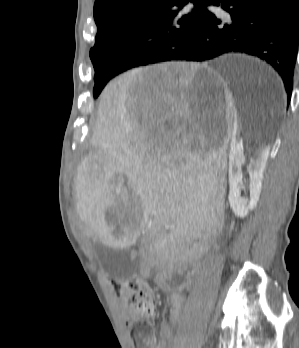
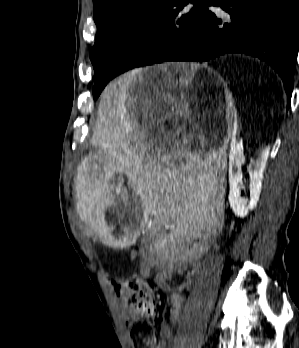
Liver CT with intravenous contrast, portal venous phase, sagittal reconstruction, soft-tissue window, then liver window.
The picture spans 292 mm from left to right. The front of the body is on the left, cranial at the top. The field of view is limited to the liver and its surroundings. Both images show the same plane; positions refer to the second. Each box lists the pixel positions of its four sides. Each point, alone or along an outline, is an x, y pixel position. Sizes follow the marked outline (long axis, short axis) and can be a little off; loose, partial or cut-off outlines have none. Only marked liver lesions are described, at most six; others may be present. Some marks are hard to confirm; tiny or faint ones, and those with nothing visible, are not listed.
At least two marked liver lesions are seen on this plane. (1) Rounded hypoattenuating lesion, 115 by 108 mm, mainly in the right lobe, abutting the liver capsule, outline (175, 59) (197, 59) (202, 68) (218, 76) (231, 100) (227, 134) (218, 149) (206, 157) (191, 157) (181, 167) (170, 169) (163, 165) (145, 165) (128, 140) (131, 125) (126, 116) (126, 90) (141, 70) (165, 66) (166, 63) (174, 63). (2) Hypoattenuating mass, 66 by 39 mm, in the liver, outline (115, 172) (117, 174) (125, 174) (127, 176) (141, 199) (143, 209) (141, 224) (135, 235) (132, 235) (131, 237) (129, 235) (126, 235) (121, 239) (115, 239) (113, 237) (111, 229) (108, 226) (104, 216) (106, 209) (110, 207) (113, 202) (112, 186) (109, 180). Lesion 1 is hypoattenuating to the liver parenchyma by about 45 HU (55 versus 100 HU). It enhances only in part, measuring from about 20 to 85 HU.